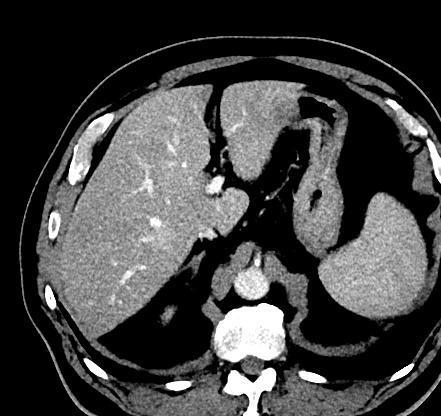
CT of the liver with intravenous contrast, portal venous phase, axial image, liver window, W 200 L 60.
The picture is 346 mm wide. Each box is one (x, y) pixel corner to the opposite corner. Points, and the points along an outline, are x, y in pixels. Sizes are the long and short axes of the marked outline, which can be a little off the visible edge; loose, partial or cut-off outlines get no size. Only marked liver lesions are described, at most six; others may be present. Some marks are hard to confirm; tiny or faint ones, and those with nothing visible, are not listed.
{"findings": "An oval hypoattenuating focal lesion is seen in the left hepatic lobe; it measures about 17 by 12 mm on this slice.", "appearance": "Its attenuation is about 55 HU; the adjacent liver is about 75 HU.", "position": "(273, 106) to (293, 120).", "impression": "Oval hypoattenuating focal lesion in the left hepatic lobe, 1.7 cm on this slice."}